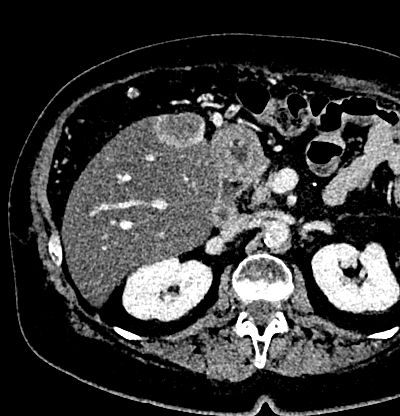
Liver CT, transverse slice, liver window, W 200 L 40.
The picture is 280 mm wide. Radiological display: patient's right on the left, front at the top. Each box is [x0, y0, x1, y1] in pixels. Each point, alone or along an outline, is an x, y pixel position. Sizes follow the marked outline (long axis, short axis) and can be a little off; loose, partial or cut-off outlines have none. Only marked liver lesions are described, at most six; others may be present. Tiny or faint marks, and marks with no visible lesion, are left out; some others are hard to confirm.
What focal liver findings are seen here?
An ovoid slightly hyperattenuating mass lesion is seen in the liver; it measures about 30 x 21 mm on this slice.
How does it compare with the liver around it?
It is hyperattenuating to the liver parenchyma by about 10 HU (35 versus 25 HU).
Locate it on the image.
Its bounding box is [160, 113, 200, 142].